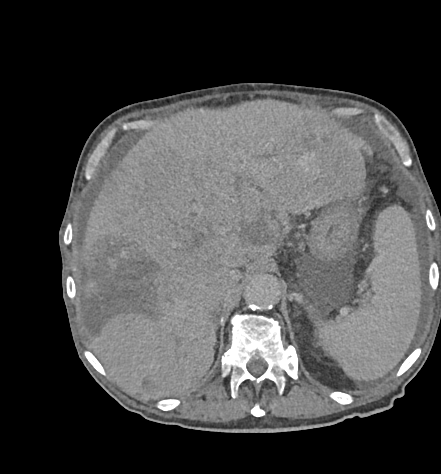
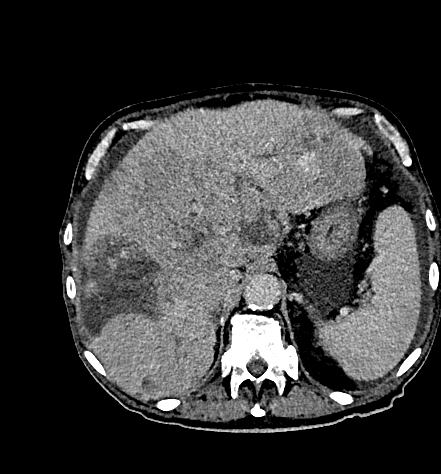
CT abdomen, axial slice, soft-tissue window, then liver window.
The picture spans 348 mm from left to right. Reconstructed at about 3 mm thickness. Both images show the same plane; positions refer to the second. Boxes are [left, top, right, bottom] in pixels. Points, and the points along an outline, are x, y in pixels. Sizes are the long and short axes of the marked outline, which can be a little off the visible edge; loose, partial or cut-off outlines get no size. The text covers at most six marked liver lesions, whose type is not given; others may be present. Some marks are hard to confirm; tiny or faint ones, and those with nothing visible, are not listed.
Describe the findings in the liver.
This slice shows at least four marked liver lesions. (1) 13.6 x 8.4 cm ovoid heterogeneous mass mostly in the right hepatic lobe, within [77, 235, 211, 393]. (2) Large heterogeneous mass lesion in the liver, at (228, 200). (3) Hypoattenuating lesion, in the liver, at (217, 314). (4) Faintly hypoattenuating lesion, in the left lobe, at (310, 141).
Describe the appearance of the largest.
Lesion 1's attenuation is heterogeneous, from about 20 to 80 HU.